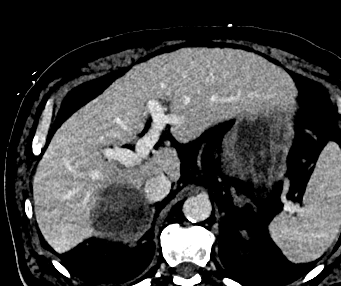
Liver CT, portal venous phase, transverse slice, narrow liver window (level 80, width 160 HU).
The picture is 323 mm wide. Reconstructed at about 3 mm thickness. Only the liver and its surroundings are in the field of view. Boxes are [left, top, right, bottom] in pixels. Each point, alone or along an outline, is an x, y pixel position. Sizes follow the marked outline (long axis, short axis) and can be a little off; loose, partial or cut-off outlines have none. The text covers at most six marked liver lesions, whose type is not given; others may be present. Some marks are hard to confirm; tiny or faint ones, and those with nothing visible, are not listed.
Findings: There is a round poorly enhancing, hypoattenuating mass lesion in the right hepatic lobe, toward the back, measuring about 59 x 55 mm. Its attenuation is about 35 HU; the adjacent liver is about 90 HU. Its edge follows 111,184 128,184 133,186 144,194 149,204 150,219 147,227 142,233 129,239 116,239 96,231 91,225 90,212 98,198 98,194 101,190.
Conclusion: Round poorly enhancing, hypoattenuating mass lesion in the right hepatic lobe, 5.9 cm on this slice.